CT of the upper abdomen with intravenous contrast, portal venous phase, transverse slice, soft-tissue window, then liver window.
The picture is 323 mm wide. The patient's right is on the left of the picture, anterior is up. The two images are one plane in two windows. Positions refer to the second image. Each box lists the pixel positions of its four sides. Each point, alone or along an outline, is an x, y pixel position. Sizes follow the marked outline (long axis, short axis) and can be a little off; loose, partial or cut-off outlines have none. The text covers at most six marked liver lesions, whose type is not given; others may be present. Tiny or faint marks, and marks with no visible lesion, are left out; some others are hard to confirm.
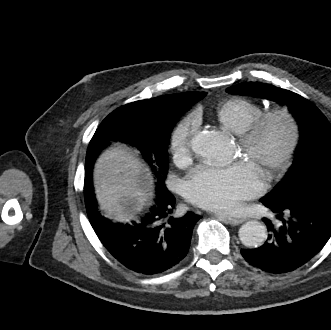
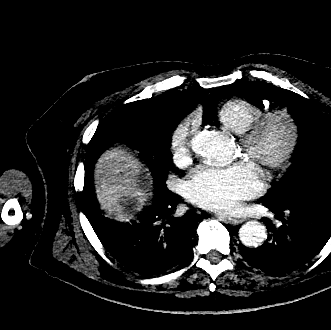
Findings: Two marked liver lesions are seen on this slice. (1) Hypoattenuating focal lesion, in the right lobe, at (144, 180). This slice passes near its upper end. (2) Rounded hypoattenuating lesion, 20 by 17 mm, in the right liver lobe, outline (126, 197) (134, 198) (137, 201) (137, 212) (135, 214) (129, 215) (124, 212) (121, 202). Lesion 1's attenuation is about 30 HU; the adjacent liver is about 70 HU.
Impression: Two liver lesions in the right lobe on this slice.